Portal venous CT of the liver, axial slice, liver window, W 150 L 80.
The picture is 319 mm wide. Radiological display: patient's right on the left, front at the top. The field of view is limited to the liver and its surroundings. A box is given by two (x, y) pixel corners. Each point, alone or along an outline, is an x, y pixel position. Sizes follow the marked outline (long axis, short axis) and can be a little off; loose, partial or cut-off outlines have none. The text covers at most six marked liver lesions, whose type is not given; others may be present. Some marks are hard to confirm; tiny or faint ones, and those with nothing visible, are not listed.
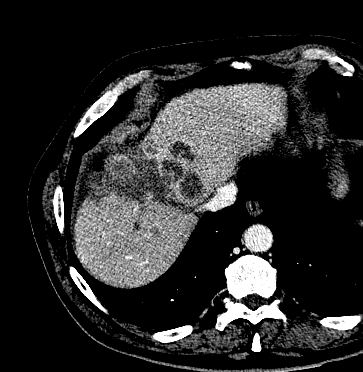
- Findings: At least two marked liver lesions are seen on this slice. (1) Large lobulated poorly enhancing, hypoattenuating lesion, mainly in the right lobe, at (131, 173). (2) Hypoattenuating lesion, in the right liver lobe, at (136, 225).
- Appearance: Lesion 1's attenuation is about 50 HU; the adjacent liver is about 85 HU. Its outline is notched, as when neighboring lesions touch.
- Impression: Multiple liver lesions in the right lobe.